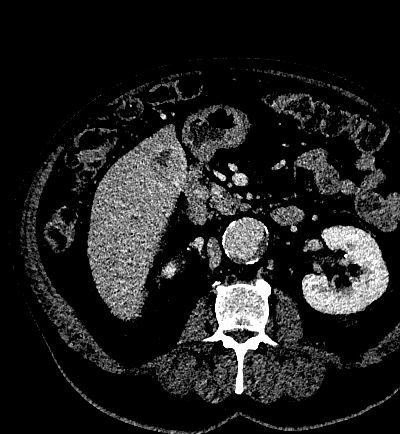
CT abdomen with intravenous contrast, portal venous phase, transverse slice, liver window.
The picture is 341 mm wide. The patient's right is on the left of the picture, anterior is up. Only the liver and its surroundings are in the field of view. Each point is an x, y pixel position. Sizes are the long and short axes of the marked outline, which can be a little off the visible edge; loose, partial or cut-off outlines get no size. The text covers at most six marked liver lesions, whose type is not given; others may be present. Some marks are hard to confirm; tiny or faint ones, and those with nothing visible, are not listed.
- Findings: Faintly hypoattenuating lesion in the liver.
- Appearance: It is hypoattenuating to the liver parenchyma by about 15 HU (80 versus 95 HU).
- Position: (166, 164).
- Impression: Faintly hypoattenuating lesion in the liver on this slice.